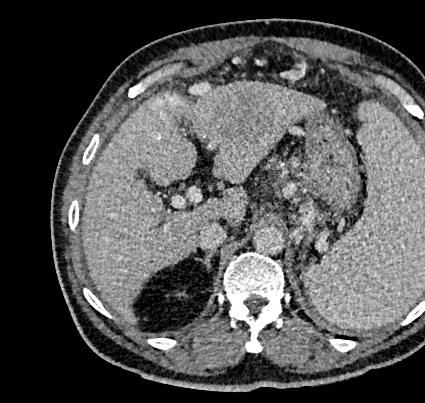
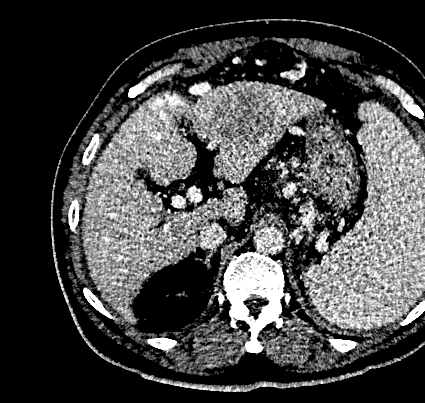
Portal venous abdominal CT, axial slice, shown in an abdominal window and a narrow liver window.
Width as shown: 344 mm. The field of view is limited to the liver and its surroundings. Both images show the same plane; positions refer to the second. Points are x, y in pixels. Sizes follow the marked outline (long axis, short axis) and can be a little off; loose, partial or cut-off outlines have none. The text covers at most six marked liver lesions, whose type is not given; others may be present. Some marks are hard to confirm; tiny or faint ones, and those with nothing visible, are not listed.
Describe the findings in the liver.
Rounded hypoattenuating lesion in the left liver lobe, about 51 by 48 mm.
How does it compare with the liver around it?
It measures about 80 HU against about 100 HU in the liver around it.